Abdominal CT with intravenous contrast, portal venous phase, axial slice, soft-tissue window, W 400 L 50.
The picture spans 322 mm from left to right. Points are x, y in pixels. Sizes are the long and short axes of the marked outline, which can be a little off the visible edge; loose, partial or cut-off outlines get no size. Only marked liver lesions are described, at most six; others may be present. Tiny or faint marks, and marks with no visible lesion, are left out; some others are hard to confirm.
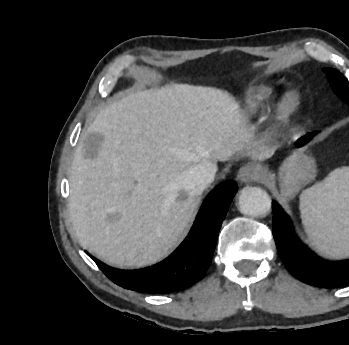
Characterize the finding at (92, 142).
Ovoid poorly enhancing, hypoattenuating lesion in the right liver lobe. It is larger on the slices below. It is hypoattenuating to the liver parenchyma by about 55 HU (50 versus 105 HU).
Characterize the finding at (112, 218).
Oval hypoattenuating lesion in the right hepatic lobe, about 14 by 10 mm. It is hypoattenuating to the liver parenchyma by about 40 HU (65 versus 105 HU).
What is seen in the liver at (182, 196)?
Hypoattenuating, poorly enhancing focal lesion in the right lobe, about 12 by 11 mm. It is hypoattenuating to the liver parenchyma by about 70 HU (50 versus 120 HU). It is well circumscribed.